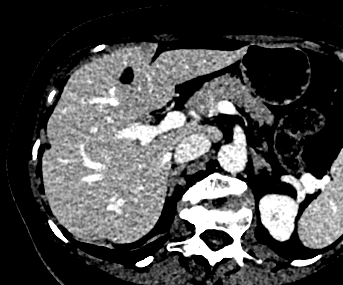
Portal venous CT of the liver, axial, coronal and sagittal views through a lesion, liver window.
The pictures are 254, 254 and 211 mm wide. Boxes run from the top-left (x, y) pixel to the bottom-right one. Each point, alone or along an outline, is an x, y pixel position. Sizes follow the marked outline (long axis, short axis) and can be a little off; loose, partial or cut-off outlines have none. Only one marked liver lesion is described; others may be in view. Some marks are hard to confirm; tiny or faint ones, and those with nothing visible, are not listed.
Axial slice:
This slice shows an ovoid hypoattenuating lesion in the liver, about 13 by 10 mm. It is well defined. Location on the image: (120, 67) to (133, 83).
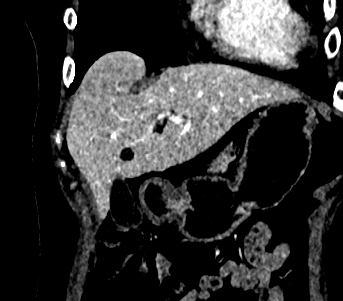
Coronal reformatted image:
11 by 10 mm. Its bounding box is (120, 147) to (133, 160).
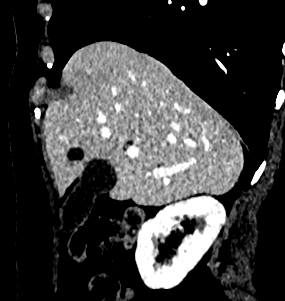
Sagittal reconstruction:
13 by 11 mm. Location on the image: (67, 147) to (83, 160).
Conclusion: The lesion is 1.0 x 1.3 x 1.0 cm in extent (transverse x anteroposterior x craniocaudal), about 0.71 mL.